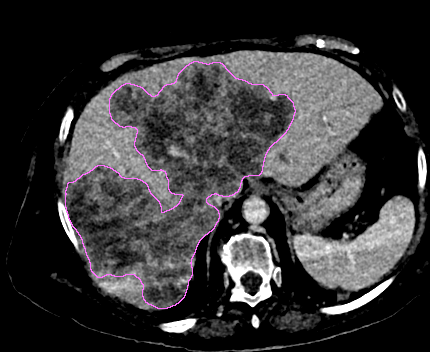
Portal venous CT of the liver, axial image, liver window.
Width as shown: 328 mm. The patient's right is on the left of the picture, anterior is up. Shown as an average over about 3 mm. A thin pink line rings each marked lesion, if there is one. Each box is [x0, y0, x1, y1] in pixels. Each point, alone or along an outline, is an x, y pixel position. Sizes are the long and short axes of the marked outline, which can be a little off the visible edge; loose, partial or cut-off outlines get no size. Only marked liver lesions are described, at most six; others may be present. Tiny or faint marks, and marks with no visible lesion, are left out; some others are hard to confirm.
There is a hypoattenuating lesion in the liver, measuring about 19.9 x 12.4 cm overall. It is hypoattenuating to the liver parenchyma by about 50 HU (60 versus 110 HU). It enhances only in part, measuring from about 35 to 95 HU. It may consist of adjoining lesions.